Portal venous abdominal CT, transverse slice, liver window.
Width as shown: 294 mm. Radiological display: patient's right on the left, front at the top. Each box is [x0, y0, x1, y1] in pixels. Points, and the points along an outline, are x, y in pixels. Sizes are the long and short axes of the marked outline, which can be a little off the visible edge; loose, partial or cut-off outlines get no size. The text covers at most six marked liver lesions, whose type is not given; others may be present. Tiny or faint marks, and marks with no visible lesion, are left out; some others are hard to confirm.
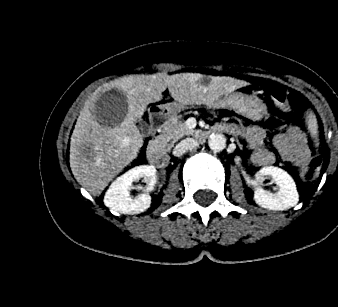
Three marked liver lesions are seen on this slice. (1) 35 by 32 mm round poorly enhancing, hypoattenuating mass lesion in the right hepatic lobe, toward the front, outline 112,88 118,89 125,94 127,99 128,109 125,118 118,125 110,127 99,124 93,118 90,111 90,107 99,92. (2) Hypoattenuating focal lesion, in the right liver lobe, at (86, 150). It is larger on the slices below. (3) Rounded hypoattenuating, poorly enhancing lesion, 10 by 9 mm, in the left lobe, subcapsular, outline 204,76 207,76 210,79 207,85 203,85 200,83 201,78. Lesion 1 is hypoattenuating to the liver parenchyma by about 50 HU (50 versus 100 HU).